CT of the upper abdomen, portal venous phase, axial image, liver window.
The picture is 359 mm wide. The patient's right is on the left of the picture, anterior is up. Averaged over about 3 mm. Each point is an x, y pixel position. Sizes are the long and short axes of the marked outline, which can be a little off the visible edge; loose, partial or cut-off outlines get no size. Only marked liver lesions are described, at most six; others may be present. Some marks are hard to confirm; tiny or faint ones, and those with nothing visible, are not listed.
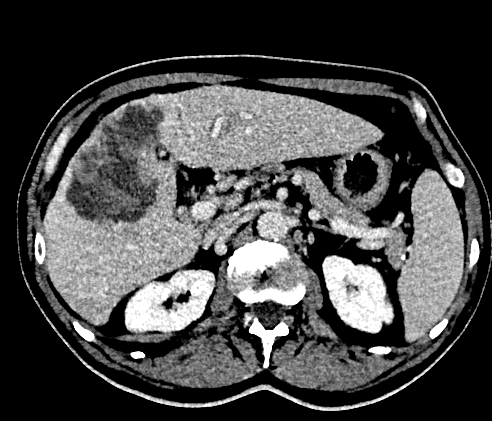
Lobulated hypoattenuating lesion in the right lobe, about 96 by 65 mm overall. Its attenuation is about 40 HU; the adjacent liver is about 95 HU. Its outline is notched, as when neighboring lesions touch. It is well defined.